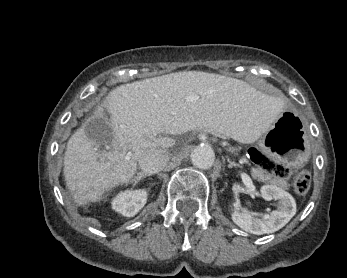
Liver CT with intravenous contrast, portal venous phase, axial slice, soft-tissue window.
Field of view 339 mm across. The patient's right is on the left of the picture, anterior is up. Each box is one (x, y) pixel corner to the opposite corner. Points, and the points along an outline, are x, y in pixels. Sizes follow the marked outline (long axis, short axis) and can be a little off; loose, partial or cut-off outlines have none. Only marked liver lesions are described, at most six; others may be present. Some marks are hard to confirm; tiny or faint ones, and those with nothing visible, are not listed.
{"findings": "Lobulated poorly enhancing, hypoattenuating lesion in the right lobe.", "appearance": "It is hypoattenuating to the liver parenchyma by about 70 HU (35 versus 105 HU). It could be a cluster of lesions or two adjacent lesions that have merged.", "position": "It lies at (99, 129).", "impression": "Lobulated poorly enhancing, hypoattenuating lesion in the right lobe."}